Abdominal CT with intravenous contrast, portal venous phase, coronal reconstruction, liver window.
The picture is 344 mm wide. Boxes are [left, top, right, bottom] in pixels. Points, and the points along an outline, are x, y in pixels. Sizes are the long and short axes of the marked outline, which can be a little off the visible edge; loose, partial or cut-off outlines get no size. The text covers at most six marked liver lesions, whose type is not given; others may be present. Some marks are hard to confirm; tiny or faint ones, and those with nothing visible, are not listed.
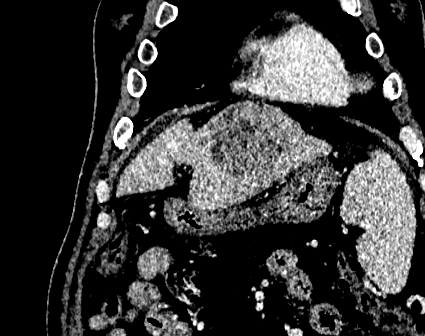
Description: Hypoattenuating lesion in the left lobe, about 75 x 63 mm. It is hypoattenuating to the liver parenchyma by about 25 HU (75 versus 100 HU). It is partially enhancing, ranging from about 35 to 105 HU. Its edge follows 240,104 270,106 286,117 292,129 291,144 277,156 272,171 261,180 256,178 253,180 250,178 248,180 236,180 212,161 208,148 200,142 207,134 210,122 216,116 230,106.
IMPRESSION: Hypoattenuating lesion in the left lobe, up to 7.5 cm here.